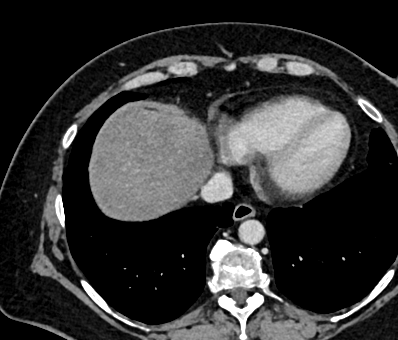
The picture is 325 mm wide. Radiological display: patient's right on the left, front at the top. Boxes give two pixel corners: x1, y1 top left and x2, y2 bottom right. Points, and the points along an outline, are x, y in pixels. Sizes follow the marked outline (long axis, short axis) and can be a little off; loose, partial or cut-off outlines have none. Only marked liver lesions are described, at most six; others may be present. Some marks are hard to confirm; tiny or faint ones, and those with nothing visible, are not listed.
Abdominal CT, axial slice, soft-tissue window.
Hypoattenuating lesion in the liver. Its attenuation is about 50 HU; the adjacent liver is about 70 HU. Position: (166, 131).